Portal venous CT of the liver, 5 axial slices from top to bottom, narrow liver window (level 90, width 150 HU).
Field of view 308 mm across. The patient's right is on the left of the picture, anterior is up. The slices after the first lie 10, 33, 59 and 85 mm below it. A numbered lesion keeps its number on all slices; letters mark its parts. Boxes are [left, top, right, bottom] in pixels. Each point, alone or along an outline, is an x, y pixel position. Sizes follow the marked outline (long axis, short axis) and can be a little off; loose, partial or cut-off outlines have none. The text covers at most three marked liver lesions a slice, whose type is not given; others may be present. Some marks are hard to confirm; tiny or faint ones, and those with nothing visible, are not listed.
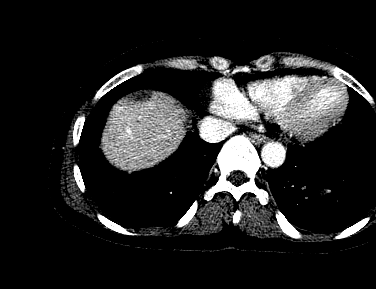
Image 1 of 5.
Two marked liver lesions are seen on this slice. (1) Hypoattenuating lesion, in the right liver lobe, toward the front, abutting the liver capsule, at (143, 95). (2) Hypoattenuating lesion in the liver, at (188, 122). This slice passes near its upper end. Lesion 1 measures about 35 HU against about 105 HU in the liver around it.
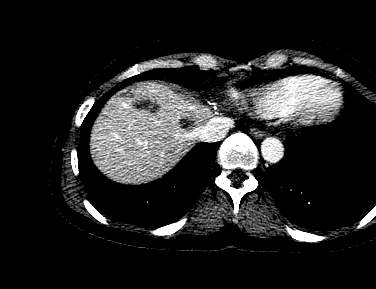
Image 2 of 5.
Two focal liver lesions are marked on this slice. (1) 1.9 x 1.0 cm poorly enhancing, hypoattenuating lesion in the right lobe, anteriorly, within [136, 99, 158, 112]. (2) Hypoattenuating, poorly enhancing lesion in the liver, at (188, 123). Lesion 1 is hypoattenuating to the liver parenchyma by about 65 HU (50 versus 115 HU). Its margin is well defined.
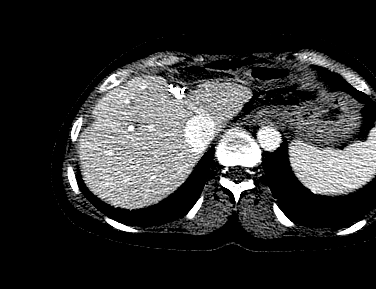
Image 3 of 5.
(3) There is a hypoattenuating focal lesion in the right liver lobe. Position: (87, 118).
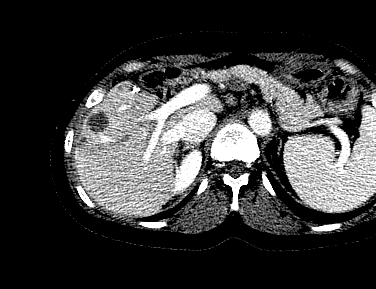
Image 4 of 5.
(4) Round poorly enhancing, hypoattenuating focal lesion in the right lobe, about 1.8 x 1.7 cm. It is hypoattenuating to the liver parenchyma by about 65 HU (50 versus 115 HU). It is well circumscribed. Location on the image: [87, 112, 108, 132].
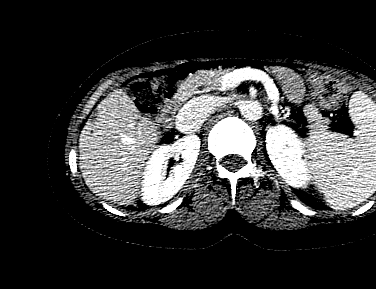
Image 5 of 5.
(5) There is a hypoattenuating lesion in the right liver lobe. It lies at (95, 114).
IMPRESSION: These slices show five marked liver lesions. The largest by volume has a longest axial diameter of 18 mm over all slices, spans 16 mm from top to bottom and holds about 2.9 mL.